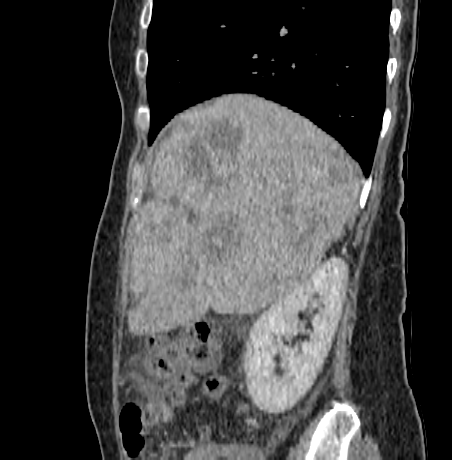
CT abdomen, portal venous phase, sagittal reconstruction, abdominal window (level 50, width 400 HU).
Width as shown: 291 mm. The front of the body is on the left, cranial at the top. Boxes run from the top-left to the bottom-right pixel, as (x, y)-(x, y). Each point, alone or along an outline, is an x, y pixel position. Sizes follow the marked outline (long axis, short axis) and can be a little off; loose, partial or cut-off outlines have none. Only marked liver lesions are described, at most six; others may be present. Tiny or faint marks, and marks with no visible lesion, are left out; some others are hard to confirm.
This plane shows three marked areas, which belong to two liver lesions. (1a) Hypoattenuating part in the right hepatic lobe, at (208, 151). (1b) Hypoattenuating part in the right liver lobe, at (220, 237). (2) Lobulated hypoattenuating lesion, in the right hepatic lobe, at (309, 227). Part 1a measures about 60 HU against about 95 HU in the liver around it. It enhances only in part, measuring from about 30 to 100 HU.